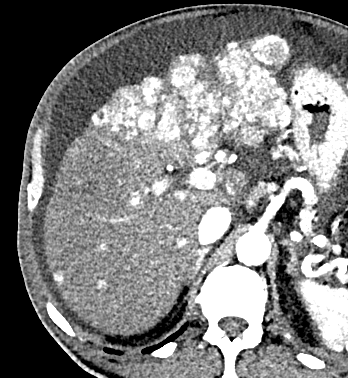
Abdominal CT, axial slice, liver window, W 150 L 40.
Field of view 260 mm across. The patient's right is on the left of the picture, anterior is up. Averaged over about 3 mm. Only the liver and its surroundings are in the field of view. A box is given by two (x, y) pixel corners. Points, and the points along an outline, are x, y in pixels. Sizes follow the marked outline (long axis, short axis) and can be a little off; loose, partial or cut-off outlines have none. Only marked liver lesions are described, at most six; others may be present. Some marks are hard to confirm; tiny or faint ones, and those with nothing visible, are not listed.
This slice shows at least six marked liver lesions. (1) Large hyperattenuating mass lesion, in the liver, at (231, 99). (2) 10 x 10 mm round hyperattenuating lesion in the right liver lobe, posteriorly, within (51, 272)-(63, 283). (3) Hyperattenuating lesion, 10 x 9 mm, in the right hepatic lobe, within (129, 192)-(140, 203). (4) Hyperattenuating lesion, 10 x 9 mm, in the right lobe, posteriorly, within (97, 278)-(108, 289). (5) 10 x 9 mm round hyperattenuating lesion in the liver, within (176, 238)-(187, 249). (6) Hyperattenuating lesion, in the liver, at (179, 197). Lesion 1 is hyperattenuating to the liver parenchyma by about 50 HU (80 versus 30 HU). Its attenuation is heterogeneous.